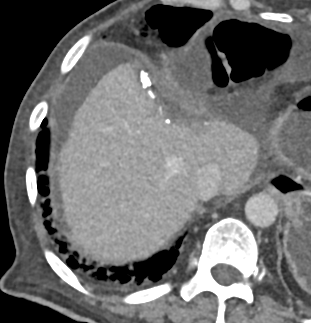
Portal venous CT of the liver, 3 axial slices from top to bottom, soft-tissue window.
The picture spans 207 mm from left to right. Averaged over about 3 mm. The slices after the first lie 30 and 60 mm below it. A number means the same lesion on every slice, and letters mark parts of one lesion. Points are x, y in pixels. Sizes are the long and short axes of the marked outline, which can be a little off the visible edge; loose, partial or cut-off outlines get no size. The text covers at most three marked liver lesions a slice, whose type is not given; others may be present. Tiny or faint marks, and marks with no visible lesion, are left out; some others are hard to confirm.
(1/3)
No marked lesion here. The liver measures about 90 HU.
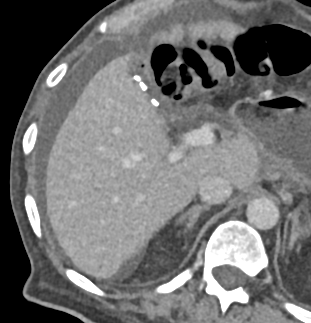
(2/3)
No focal liver lesion is marked on this slice. The liver measures about 90 HU.
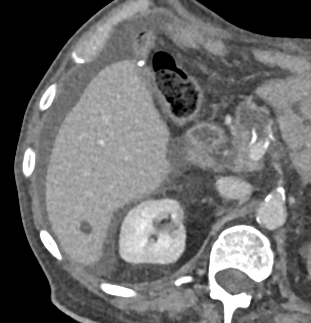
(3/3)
(1) Hypoattenuating lesion in the right liver lobe, toward the back, about 10 x 8 mm. It measures about 10 HU against about 90 HU in the liver around it. It is well circumscribed. Position: (86, 228).
Conclusion: The scan holds one marked liver lesion in the right lobe. It has a longest axial diameter of 10 mm over all slices, spans 10 mm from top to bottom and holds about 0.43 mL.